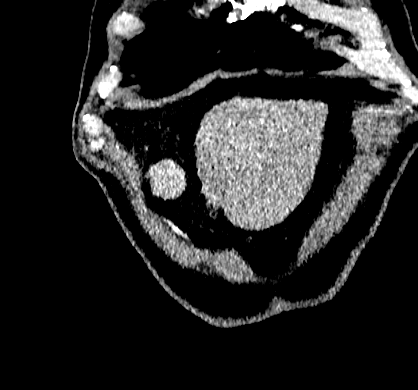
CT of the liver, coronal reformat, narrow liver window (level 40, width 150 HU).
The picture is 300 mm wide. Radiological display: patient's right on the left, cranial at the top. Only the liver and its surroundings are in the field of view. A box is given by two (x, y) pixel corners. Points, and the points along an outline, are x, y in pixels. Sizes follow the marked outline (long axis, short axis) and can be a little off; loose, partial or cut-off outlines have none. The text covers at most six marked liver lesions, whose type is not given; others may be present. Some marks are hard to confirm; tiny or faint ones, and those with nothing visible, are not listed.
- Findings: A hyperattenuating focal lesion is seen in the liver; it measures about 28 x 27 mm on this plane.
- Appearance: It measures about 80 HU against about 60 HU in the liver around it.
- Position: Its edge follows (156, 163) (171, 163) (174, 164) (176, 170) (186, 171) (186, 177) (182, 179) (183, 187) (180, 189) (179, 194) (176, 194) (174, 198) (160, 198) (156, 189) (152, 187) (151, 182) (155, 178) (153, 176) (153, 173).
- Impression: Hyperattenuating focal lesion in the liver, up to 2.8 cm here.